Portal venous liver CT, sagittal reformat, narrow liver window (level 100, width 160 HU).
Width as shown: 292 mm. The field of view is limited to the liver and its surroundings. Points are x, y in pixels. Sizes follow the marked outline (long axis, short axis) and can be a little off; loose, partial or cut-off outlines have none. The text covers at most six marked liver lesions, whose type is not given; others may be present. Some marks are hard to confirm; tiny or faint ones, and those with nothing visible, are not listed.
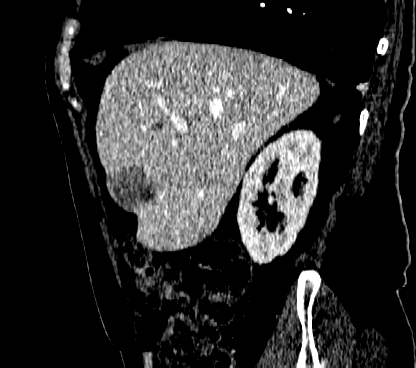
Hypoattenuating lesion in the liver, subcapsular, about 34 x 31 mm. Its attenuation is about 70 HU; the adjacent liver is about 115 HU.